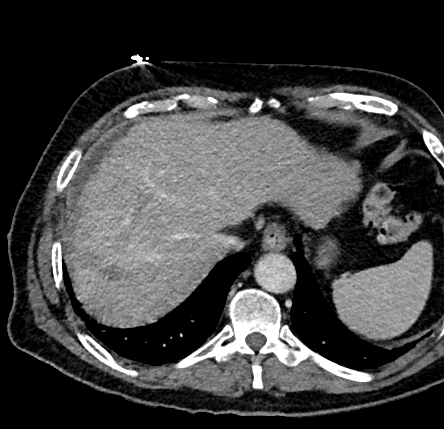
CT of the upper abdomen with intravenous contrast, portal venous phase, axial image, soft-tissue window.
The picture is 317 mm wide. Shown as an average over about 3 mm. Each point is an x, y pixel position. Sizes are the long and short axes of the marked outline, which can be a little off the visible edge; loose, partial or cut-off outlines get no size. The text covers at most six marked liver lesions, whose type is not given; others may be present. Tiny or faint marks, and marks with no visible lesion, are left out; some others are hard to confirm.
FINDINGS: Ovoid hypoattenuating, poorly enhancing focal lesion in the right lobe, posteriorly. It is larger on the slices above. It measures about 45 HU against about 85 HU in the liver around it. Position: (113, 272).
Impression: Ovoid hypoattenuating, poorly enhancing focal lesion in the right lobe on this slice.